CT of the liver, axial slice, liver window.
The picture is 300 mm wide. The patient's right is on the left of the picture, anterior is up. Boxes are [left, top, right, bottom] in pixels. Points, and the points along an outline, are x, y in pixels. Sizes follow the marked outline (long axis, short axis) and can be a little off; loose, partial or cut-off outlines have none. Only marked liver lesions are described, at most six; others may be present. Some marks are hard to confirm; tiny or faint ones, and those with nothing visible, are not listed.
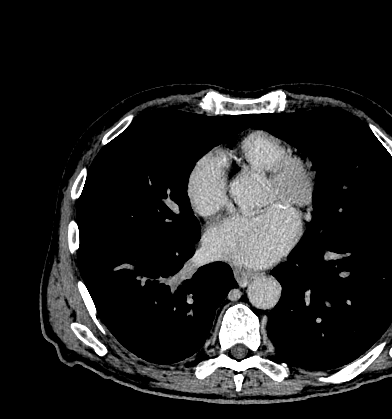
No marked lesion here.